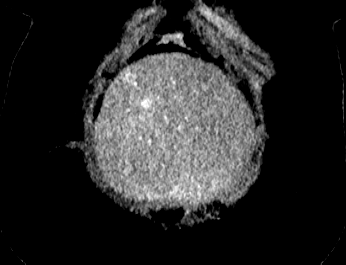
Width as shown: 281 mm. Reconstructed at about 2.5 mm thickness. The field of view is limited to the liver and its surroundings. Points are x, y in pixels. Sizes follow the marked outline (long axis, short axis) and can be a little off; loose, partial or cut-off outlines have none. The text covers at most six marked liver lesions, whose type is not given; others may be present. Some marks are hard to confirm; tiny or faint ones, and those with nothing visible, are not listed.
CT abdomen, coronal reformatted image, narrow liver window (level 60, width 150 HU).
There is a hyperattenuating focal lesion in the liver. Its attenuation is about 90 HU; the adjacent liver is about 70 HU. Location on the image: (128, 77).